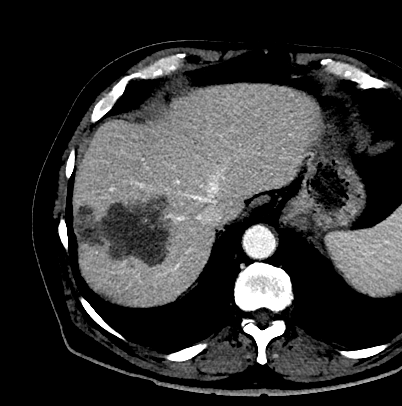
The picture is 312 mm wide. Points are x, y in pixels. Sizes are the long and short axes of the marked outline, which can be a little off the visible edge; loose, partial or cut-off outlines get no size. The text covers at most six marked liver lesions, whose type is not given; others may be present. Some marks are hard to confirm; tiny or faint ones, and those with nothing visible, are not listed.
CT abdomen with intravenous contrast, portal venous phase, transverse slice, liver window.
Findings: This slice shows a lobulated hypoattenuating, poorly enhancing lesion in the right hepatic lobe, about 7.8 x 5.7 cm overall. It measures about 35 HU against about 90 HU in the liver around it. It may consist of adjoining lesions.
Conclusion: Lobulated hypoattenuating, poorly enhancing lesion in the right hepatic lobe, 7.8 cm on this slice.